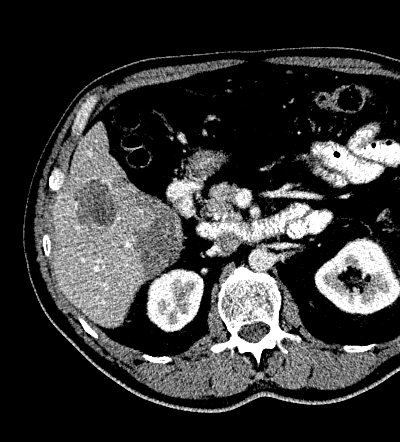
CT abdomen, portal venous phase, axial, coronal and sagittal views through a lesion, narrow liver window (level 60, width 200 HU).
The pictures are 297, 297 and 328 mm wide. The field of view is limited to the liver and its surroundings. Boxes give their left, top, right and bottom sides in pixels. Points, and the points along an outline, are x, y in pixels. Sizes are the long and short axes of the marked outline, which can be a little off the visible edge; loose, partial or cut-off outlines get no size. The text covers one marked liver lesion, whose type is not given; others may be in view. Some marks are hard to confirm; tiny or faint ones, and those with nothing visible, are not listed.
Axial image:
Round hypoattenuating, poorly enhancing lesion in the right hepatic lobe, about 37 x 33 mm. It measures about 45 HU against about 80 HU in the liver around it. It lies within left=74, top=180, right=118, bottom=227.
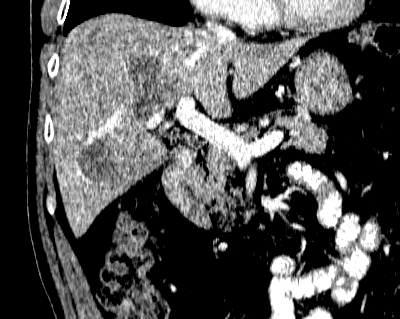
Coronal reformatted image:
39 x 31 mm. Location on the image: left=76, top=137, right=122, bottom=185.
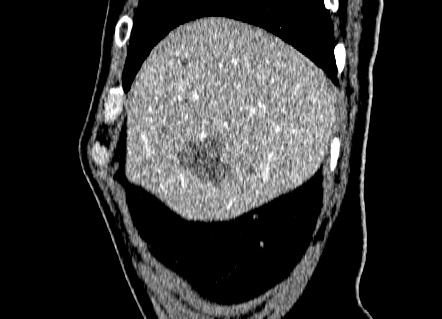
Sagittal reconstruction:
41 x 35 mm. Location on the image: left=178, top=133, right=229, bottom=187.
Conclusion: The lesion spans 37 mm transverse, 39 mm anteroposterior and 40 mm craniocaudal, volume about 24 mL.